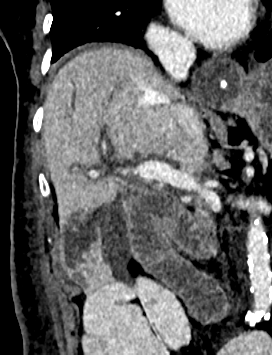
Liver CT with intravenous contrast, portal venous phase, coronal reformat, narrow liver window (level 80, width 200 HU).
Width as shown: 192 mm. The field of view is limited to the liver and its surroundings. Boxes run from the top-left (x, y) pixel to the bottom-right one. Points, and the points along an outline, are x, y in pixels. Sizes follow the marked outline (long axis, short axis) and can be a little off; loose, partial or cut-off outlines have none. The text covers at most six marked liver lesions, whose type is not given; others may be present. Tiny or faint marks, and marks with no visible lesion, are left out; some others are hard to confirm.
On this image: This plane shows a lobulated hypoattenuating lesion in the right lobe. It is hypoattenuating to the liver parenchyma by about 55 HU (40 versus 95 HU). It enhances only in part, measuring from about 20 to 85 HU. Its outline is notched, as when neighboring lesions touch. Position: (76, 248).
Conclusion: Lobulated hypoattenuating lesion in the right lobe on this plane.